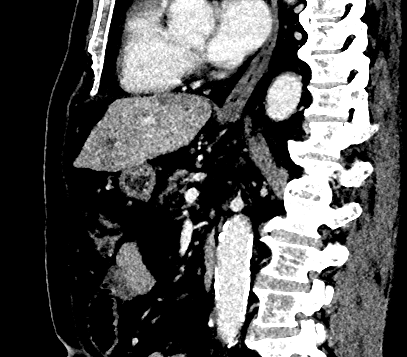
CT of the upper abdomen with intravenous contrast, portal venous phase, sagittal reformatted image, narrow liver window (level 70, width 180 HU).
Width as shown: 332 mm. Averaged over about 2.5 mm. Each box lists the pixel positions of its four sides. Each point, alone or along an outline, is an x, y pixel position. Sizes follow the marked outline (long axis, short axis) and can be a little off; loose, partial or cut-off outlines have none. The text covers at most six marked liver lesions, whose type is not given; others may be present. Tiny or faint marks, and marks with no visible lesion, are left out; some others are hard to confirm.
A slightly hypoattenuating lesion is seen in the left liver lobe. Its attenuation is about 65 HU; the adjacent liver is about 80 HU. It lies at (106, 146).